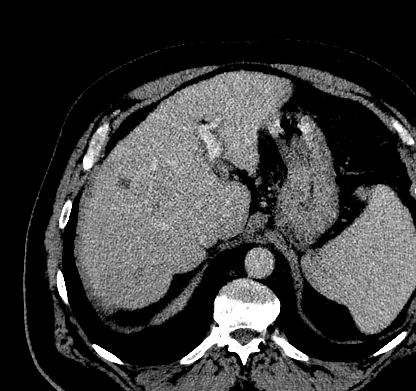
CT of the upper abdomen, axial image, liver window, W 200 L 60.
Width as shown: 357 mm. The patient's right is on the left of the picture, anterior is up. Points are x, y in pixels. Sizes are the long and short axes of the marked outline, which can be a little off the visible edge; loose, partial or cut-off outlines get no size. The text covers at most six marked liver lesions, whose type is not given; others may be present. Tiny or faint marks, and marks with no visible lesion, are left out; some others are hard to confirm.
Description: Rounded hypoattenuating lesion in the right hepatic lobe, about 12 by 11 mm. It measures about 30 HU against about 75 HU in the liver around it. Location on the image: (124, 182).
Summary: Rounded hypoattenuating lesion, 1.2 cm, in the right hepatic lobe.